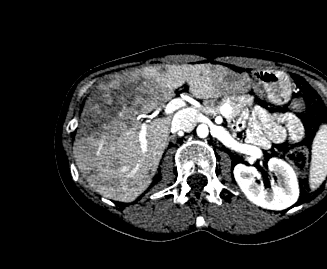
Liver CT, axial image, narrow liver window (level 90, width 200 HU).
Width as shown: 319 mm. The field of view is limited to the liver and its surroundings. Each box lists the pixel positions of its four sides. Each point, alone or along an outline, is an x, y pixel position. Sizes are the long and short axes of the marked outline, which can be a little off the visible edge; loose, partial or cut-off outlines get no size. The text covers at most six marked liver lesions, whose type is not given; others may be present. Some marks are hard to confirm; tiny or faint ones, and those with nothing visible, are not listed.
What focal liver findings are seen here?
There are five marked areas on this slice; they are parts of four liver lesions. (1a) Large hypoattenuating part, mostly in the right hepatic lobe, at (110, 111). (1b) Hypoattenuating part in the right liver lobe, toward the back, at (113, 183). (2) Hypoattenuating lesion, in the left hepatic lobe, at (235, 78). (3) Hypoattenuating focal lesion, in the right liver lobe, at (116, 164). (4) 8 mm hypoattenuating focal lesion in the liver, within left=159, top=66, right=166, bottom=72. Lesion 4 is too small to characterize.
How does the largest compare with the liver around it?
Part 1a is hypoattenuating to the liver parenchyma by about 35 HU (70 versus 105 HU). Its outline is notched, as when neighboring lesions touch.